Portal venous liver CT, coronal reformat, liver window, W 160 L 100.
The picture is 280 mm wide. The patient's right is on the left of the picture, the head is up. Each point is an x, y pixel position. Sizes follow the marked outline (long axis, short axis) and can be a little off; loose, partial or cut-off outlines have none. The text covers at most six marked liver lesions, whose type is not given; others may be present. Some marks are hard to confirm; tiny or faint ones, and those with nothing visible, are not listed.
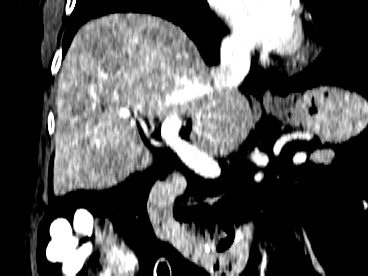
On this image: A lobulated slightly hypoattenuating lesion is seen in the right lobe. It measures about 100 HU against about 115 HU in the liver around it. It could be a cluster of lesions or two adjacent lesions that have merged. Location on the image: (91, 45).
Summary: Lobulated slightly hypoattenuating lesion in the right lobe on this plane.